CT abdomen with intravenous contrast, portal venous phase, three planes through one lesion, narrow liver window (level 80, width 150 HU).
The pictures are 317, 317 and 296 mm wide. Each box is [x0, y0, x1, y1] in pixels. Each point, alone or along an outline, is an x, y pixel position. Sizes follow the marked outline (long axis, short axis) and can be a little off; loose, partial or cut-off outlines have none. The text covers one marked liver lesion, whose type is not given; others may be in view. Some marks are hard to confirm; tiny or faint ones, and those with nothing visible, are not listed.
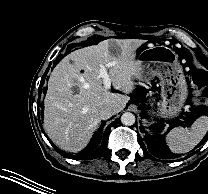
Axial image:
Ovoid hypoattenuating lesion in the left liver lobe, about 2.9 x 2.1 cm. It is hypoattenuating to the liver parenchyma by about 25 HU (70 versus 95 HU). Its edge follows 110,40 115,40 119,44 121,48 121,53 120,55 117,57 112,56 108,51 108,47 109,46 108,45 108,42.
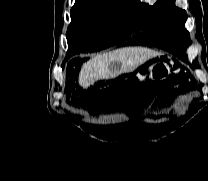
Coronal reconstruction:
2.3 x 2.0 cm. Outline: 113,60 118,60 118,61 121,63 121,67 120,68 120,70 118,72 118,73 116,74 111,73 111,72 108,69 108,66 109,64 111,62 112,62.
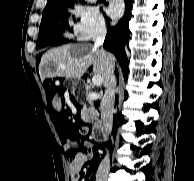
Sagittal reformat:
2.9 x 2.1 cm. Outline: 48,60 54,60 54,61 56,62 57,64 56,70 54,71 53,73 49,73 48,74 42,74 40,70 41,64 45,62 47,62.
Impression: The lesion has a longest axial diameter of 29 mm over all slices, spans 22 mm from top to bottom and holds about 6.7 mL.